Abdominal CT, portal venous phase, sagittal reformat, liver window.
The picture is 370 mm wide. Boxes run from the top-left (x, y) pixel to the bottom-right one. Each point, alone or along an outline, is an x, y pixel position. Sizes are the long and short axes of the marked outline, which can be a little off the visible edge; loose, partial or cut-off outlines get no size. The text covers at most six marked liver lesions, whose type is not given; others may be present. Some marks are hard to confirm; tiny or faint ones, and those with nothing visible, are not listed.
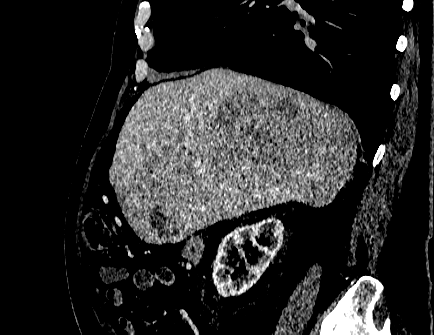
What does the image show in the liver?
At least two marked liver lesions are seen on this plane. (1) Large mildly hypoattenuating mass, mostly in the right hepatic lobe, abutting the liver capsule, at (304, 146). (2) Hypoattenuating lesion in the liver, at (165, 221).
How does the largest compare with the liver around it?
Lesion 1 measures about 80 HU against about 95 HU in the liver around it.